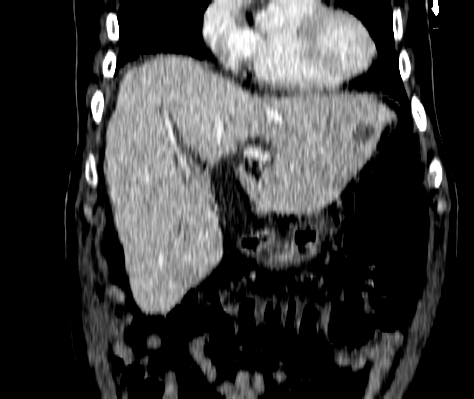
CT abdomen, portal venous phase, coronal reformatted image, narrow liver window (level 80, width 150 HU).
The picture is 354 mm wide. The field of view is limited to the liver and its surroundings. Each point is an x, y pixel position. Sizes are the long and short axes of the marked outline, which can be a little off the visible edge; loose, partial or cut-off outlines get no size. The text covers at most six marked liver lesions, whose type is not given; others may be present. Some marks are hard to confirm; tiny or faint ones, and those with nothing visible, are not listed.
Description: This plane shows a rounded poorly enhancing, hypoattenuating lesion in the left hepatic lobe, about 19 x 17 mm. Its attenuation is about 60 HU; the adjacent liver is about 95 HU.
IMPRESSION: Rounded poorly enhancing, hypoattenuating lesion in the left hepatic lobe, 1.9 cm on this plane.